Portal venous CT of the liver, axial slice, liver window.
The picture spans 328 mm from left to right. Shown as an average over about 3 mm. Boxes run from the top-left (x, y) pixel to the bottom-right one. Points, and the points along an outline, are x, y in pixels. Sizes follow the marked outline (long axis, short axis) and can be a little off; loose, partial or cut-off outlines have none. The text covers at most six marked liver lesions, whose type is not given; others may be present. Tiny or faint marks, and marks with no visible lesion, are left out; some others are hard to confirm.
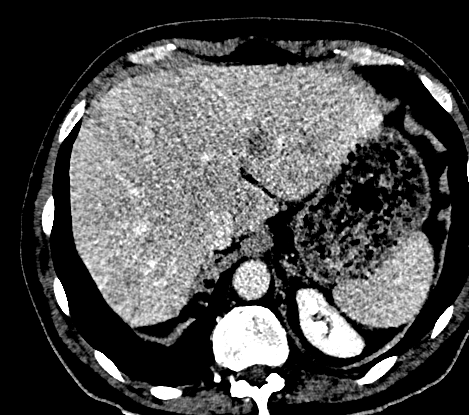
Description: There is a poorly enhancing, hypoattenuating lesion in the left hepatic lobe, measuring about 18 x 16 mm. Its attenuation is about 60 HU; the adjacent liver is about 95 HU. It lies within (248, 132) to (270, 155).
Conclusion: Poorly enhancing, hypoattenuating lesion, 1.8 cm, in the left hepatic lobe.